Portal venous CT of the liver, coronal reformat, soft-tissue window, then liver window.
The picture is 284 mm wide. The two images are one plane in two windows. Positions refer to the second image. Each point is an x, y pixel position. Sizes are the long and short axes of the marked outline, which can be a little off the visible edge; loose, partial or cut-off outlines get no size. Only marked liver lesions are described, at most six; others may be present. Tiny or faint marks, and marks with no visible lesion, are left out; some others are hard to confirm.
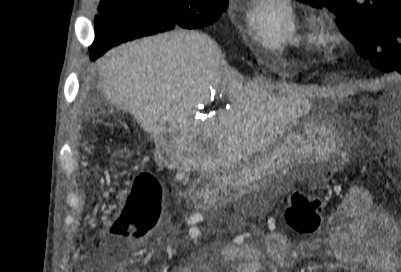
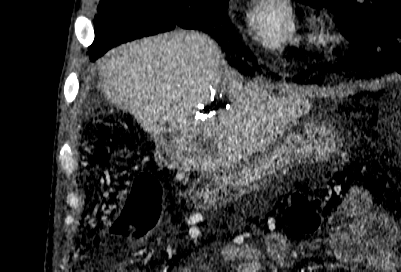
On this image: This plane shows two marked areas that join into one lesion outside it. (1a) Hypoattenuating part, 2.2 x 1.7 cm, mostly in the left hepatic lobe, at (200, 146). (1b) Hypoattenuating part, in the liver, at (166, 153). Part 1a is hypoattenuating to the liver parenchyma by about 25 HU (50 versus 75 HU).